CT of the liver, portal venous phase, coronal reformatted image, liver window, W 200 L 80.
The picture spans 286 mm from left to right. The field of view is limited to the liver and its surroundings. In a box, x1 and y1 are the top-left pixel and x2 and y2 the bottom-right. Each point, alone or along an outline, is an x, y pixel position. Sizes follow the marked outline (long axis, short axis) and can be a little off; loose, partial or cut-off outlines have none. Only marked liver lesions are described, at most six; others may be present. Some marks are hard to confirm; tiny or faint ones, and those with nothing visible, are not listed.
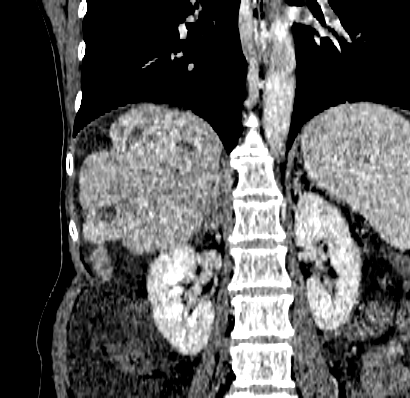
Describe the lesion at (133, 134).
Hypoattenuating, poorly enhancing focal lesion in the right lobe. This plane passes near its edge. It is hypoattenuating to the liver parenchyma by about 60 HU (50 versus 110 HU). Its margin is well defined.
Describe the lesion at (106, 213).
Poorly enhancing, hypoattenuating lesion in the right hepatic lobe, about 15 by 13 mm. It measures about 50 HU against about 105 HU in the liver around it. It is well defined.